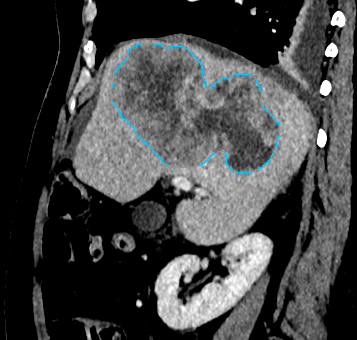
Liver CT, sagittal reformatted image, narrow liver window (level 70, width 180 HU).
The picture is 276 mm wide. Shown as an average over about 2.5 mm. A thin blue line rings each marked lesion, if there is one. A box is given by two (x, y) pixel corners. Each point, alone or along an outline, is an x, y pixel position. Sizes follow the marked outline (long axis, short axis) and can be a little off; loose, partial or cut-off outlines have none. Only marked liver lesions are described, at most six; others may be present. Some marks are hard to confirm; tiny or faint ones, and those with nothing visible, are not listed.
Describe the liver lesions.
Hypoattenuating lesion in the liver, about 13.7 x 8.9 cm.
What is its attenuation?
It measures about 50 HU against about 90 HU in the liver around it. It is heterogeneous, ranging from about 20 to 80 HU.